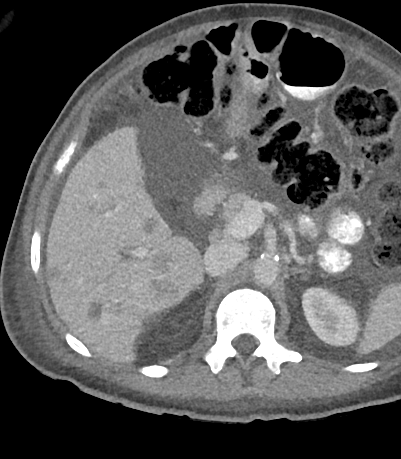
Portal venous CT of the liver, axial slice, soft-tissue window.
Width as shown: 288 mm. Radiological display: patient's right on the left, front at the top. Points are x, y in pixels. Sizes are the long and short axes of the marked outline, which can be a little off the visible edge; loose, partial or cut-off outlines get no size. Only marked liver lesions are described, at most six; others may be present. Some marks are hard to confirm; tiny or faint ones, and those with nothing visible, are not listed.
Description: This slice shows five marked liver lesions. (1) Ovoid hypoattenuating focal lesion, in the right hepatic lobe, at (165, 290). It is larger on the slices above. (2) 1.6 x 1.3 cm round hypoattenuating lesion in the right liver lobe, at (161, 262). (3) 1.3 x 1.1 cm round hypoattenuating, poorly enhancing focal lesion in the right liver lobe, toward the back, at (95, 310). (4) Hypoattenuating lesion, 1.2 x 1.0 cm, in the right hepatic lobe, at (151, 224). (5) Hypoattenuating focal lesion, 0.8 cm, in the right hepatic lobe, at (53, 273). Lesion 1's attenuation is about 80 HU; the adjacent liver is about 105 HU.
Summary: Multiple liver lesions in the right lobe. All are hypoattenuating to the liver.